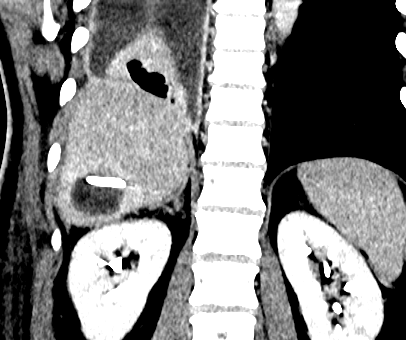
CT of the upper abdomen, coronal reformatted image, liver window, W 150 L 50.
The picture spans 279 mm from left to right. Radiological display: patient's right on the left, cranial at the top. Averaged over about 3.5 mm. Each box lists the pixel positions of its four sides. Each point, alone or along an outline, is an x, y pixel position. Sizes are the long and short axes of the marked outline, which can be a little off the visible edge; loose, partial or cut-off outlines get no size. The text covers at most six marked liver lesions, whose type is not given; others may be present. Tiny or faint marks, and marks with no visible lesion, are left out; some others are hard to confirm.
Findings: This plane shows a heterogeneous lesion in the right hepatic lobe, about 3.5 x 2.9 cm. A markedly hyperattenuating focus of over 1000 HU lies within it at (98, 181). Its bounding box is left=72, top=173, right=122, bottom=216.
Impression: Heterogeneous lesion in the right hepatic lobe, 3.5 cm on this plane.